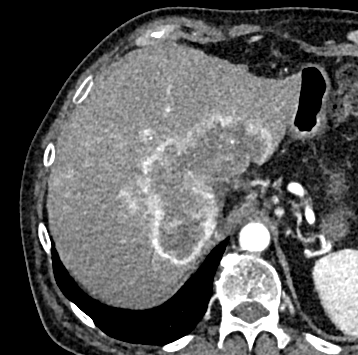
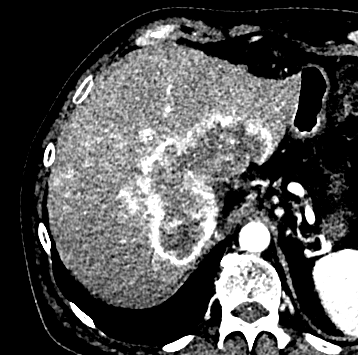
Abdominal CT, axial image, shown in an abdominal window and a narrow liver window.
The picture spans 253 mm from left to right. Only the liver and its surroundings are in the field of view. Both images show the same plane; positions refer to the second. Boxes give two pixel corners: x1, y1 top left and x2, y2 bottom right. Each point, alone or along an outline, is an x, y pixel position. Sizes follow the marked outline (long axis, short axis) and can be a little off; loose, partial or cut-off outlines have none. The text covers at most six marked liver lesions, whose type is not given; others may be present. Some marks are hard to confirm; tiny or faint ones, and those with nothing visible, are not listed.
Large lesion in the liver. Its attenuation is heterogeneous, from about 25 to 100 HU. It could be a cluster of lesions or two adjacent lesions that have merged. Position: (220, 156).